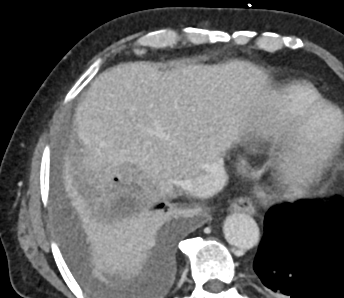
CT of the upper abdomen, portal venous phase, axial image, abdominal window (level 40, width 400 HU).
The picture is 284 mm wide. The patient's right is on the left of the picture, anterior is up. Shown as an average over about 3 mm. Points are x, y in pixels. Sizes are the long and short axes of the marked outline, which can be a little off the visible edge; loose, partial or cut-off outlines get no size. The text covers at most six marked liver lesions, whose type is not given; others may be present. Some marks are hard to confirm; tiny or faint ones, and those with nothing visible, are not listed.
Large hypoattenuating mass lesion mostly in the right hepatic lobe. It measures about 60 HU against about 100 HU in the liver around it. It is partially enhancing, ranging from about 25 to 90 HU. It lies at (111, 193).